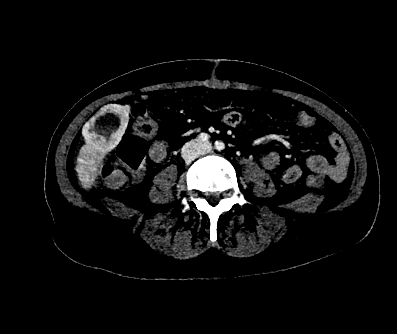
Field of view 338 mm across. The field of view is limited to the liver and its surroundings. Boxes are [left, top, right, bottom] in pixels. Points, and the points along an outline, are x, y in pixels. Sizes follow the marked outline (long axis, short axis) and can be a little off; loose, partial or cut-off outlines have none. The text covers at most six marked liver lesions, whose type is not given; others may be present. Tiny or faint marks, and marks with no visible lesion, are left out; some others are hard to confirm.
CT abdomen, portal venous phase, transverse slice, liver window, W 160 L 90.
{"findings": "A mass is seen in the right liver lobe, anteriorly, subcapsular.", "appearance": "It enhances only in part, measuring from about 10 to 120 HU.", "position": "(108, 125).", "impression": "Mass in the right liver lobe."}